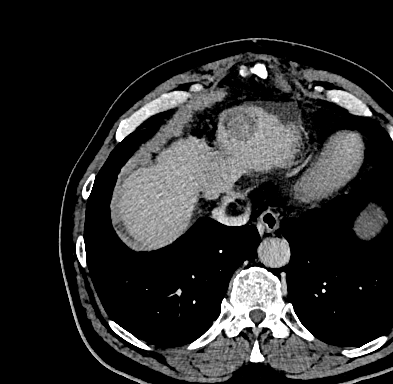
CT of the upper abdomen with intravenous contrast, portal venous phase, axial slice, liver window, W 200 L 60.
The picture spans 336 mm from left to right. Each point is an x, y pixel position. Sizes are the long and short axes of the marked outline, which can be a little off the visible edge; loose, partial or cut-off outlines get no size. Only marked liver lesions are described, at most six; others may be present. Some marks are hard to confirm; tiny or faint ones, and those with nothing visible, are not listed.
On this image: This slice shows a round hypoattenuating mass lesion in the left liver lobe, about 32 by 29 mm. It measures about 55 HU against about 80 HU in the liver around it.
Summary: Round hypoattenuating mass lesion, 3.2 cm, in the left liver lobe.